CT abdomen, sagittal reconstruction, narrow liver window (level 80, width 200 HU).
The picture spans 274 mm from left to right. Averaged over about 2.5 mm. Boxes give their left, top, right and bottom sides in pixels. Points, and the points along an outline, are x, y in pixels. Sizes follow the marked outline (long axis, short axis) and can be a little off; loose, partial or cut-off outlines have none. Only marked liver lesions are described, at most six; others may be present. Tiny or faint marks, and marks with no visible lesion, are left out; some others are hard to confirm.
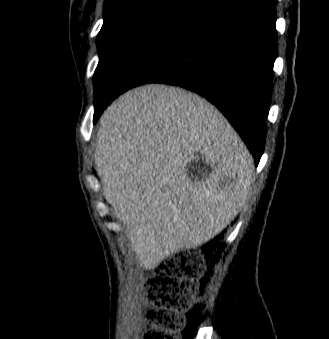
{"findings": "Two focal liver lesions are marked on this plane. (1) Round hypoattenuating focal lesion, 25 by 23 mm, in the right hepatic lobe, outline (196, 153) (200, 153) (212, 167) (212, 172) (207, 178) (200, 181) (190, 180) (185, 173) (186, 164) (195, 156). (2) Oval hypoattenuating focal lesion, in the right liver lobe, toward the back, at (226, 180). This plane passes near its edge.", "appearance": "Lesion 1's attenuation is about 40 HU; the adjacent liver is about 90 HU.", "impression": "Multiple liver lesions in the right lobe, up to 2.5 cm here."}